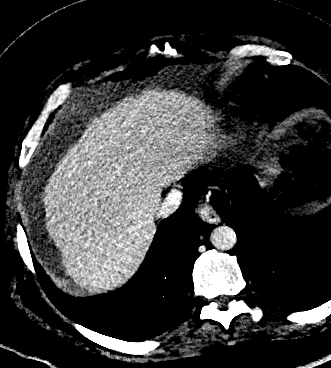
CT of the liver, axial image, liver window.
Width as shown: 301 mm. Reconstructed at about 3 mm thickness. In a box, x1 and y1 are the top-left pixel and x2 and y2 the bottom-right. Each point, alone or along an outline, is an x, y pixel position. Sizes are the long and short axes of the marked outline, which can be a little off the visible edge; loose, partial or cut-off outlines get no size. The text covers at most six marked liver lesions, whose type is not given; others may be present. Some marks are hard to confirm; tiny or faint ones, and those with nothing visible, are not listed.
No marked lesion here.